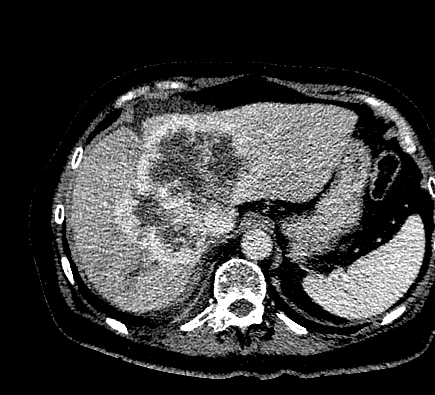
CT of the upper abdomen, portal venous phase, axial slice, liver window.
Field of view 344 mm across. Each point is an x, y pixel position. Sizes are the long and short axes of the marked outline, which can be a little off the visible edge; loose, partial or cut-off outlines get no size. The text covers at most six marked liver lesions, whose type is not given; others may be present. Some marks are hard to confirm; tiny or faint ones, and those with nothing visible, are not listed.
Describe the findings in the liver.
There is a lesion with heterogeneous enhancement in the liver, measuring about 115 by 84 mm.
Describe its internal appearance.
It enhances only in part, measuring from about 15 to 135 HU.